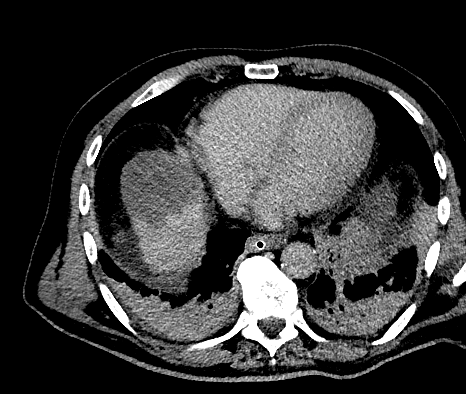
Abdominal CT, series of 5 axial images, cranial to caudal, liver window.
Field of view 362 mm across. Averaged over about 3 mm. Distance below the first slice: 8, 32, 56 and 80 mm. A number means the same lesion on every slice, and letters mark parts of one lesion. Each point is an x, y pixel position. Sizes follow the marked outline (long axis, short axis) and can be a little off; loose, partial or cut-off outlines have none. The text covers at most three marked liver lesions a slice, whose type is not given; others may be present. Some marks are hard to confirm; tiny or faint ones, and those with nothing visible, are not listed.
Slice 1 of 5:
(1) This slice shows a round hypoattenuating lesion mainly in the right lobe, subcapsular, about 63 by 56 mm. It is hypoattenuating to the liver parenchyma by about 25 HU (45 versus 70 HU).
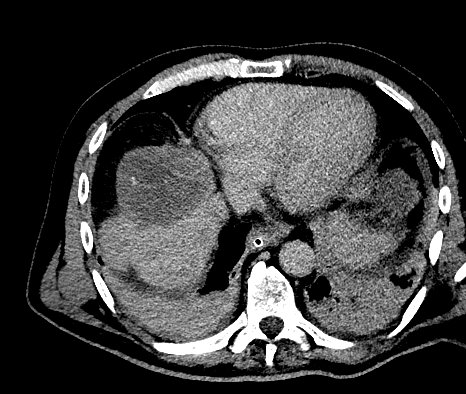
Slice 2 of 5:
(1) Hypoattenuating lesion mainly in the right lobe, about 76 by 64 mm. It is hypoattenuating to the liver parenchyma by about 30 HU (40 versus 70 HU).
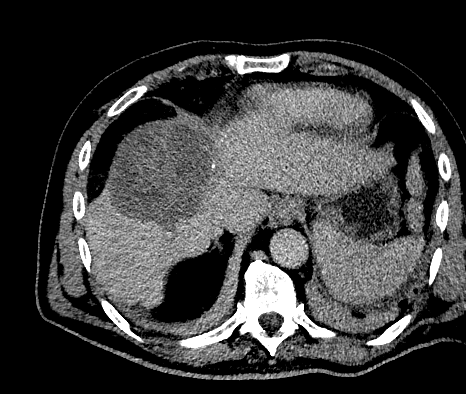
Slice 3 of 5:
(1) There is a hypoattenuating mass mainly in the right lobe, measuring about 94 by 80 mm. Its attenuation is about 40 HU; the adjacent liver is about 70 HU.
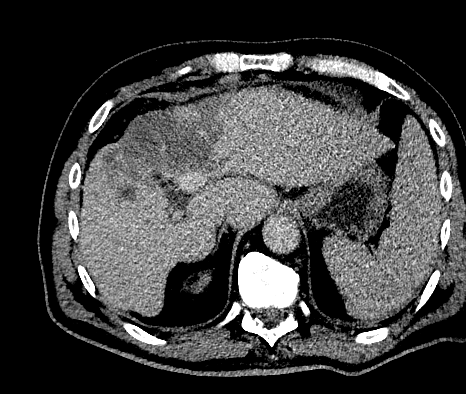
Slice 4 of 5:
(1) A hypoattenuating lesion is seen mostly in the right hepatic lobe; it measures about 110 by 60 mm overall on this slice. It measures about 45 HU against about 70 HU in the liver around it. It may consist of adjoining lesions.
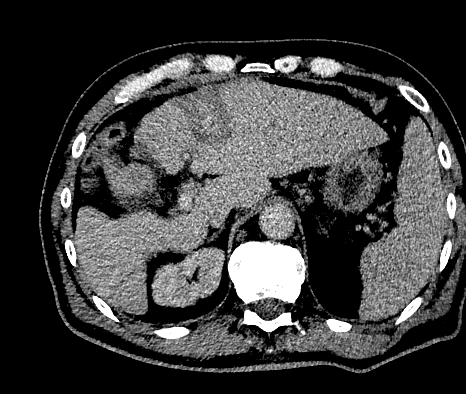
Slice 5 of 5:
(1) Rounded slightly hypoattenuating mass in the liver, about 45 by 40 mm. Its attenuation is about 55 HU; the adjacent liver is about 70 HU.
Impression: These slices show one marked liver lesion in both lobes. It is 14.1 x 12.0 x 15.7 cm in extent (transverse x anteroposterior x craniocaudal), about 430 mL.